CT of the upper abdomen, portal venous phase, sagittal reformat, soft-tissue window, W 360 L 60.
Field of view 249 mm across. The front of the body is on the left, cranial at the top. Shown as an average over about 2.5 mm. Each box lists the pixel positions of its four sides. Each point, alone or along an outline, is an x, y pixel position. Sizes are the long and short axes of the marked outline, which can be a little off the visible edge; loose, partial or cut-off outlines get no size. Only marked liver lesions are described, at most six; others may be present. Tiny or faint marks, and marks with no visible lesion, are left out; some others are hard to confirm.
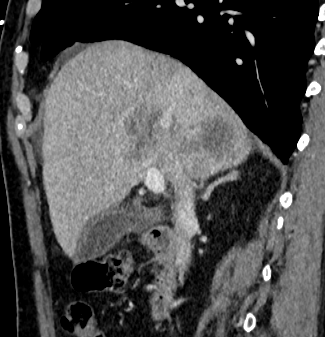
This plane shows a large hypoattenuating mass in the liver. It is hypoattenuating to the liver parenchyma by about 30 HU (65 versus 95 HU). It enhances only in part, measuring from about 25 to 100 HU. It may consist of adjoining lesions. Location on the image: (163, 147).